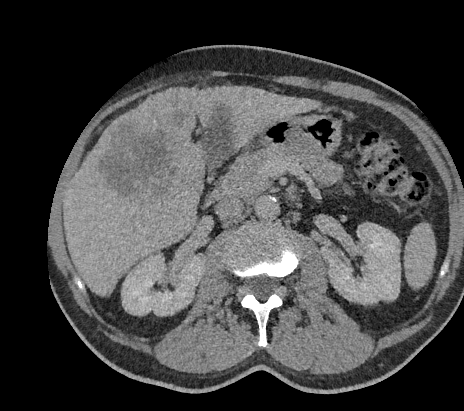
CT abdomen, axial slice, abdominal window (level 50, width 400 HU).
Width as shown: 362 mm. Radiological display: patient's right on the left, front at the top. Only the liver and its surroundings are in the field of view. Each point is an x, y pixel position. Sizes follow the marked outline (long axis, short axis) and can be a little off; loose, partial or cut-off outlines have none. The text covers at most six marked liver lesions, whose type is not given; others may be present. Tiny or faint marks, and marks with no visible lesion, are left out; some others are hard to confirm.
Findings: One marked liver lesion appears as two separate parts on this slice. (1a) Large hypoattenuating part mostly in the right hepatic lobe, at (137, 161). It is larger on the slices above. (1b) Round hypoattenuating part in the liver, at (180, 118). It is larger on the slices above. Part 1a measures about 45 HU against about 80 HU in the liver around it.